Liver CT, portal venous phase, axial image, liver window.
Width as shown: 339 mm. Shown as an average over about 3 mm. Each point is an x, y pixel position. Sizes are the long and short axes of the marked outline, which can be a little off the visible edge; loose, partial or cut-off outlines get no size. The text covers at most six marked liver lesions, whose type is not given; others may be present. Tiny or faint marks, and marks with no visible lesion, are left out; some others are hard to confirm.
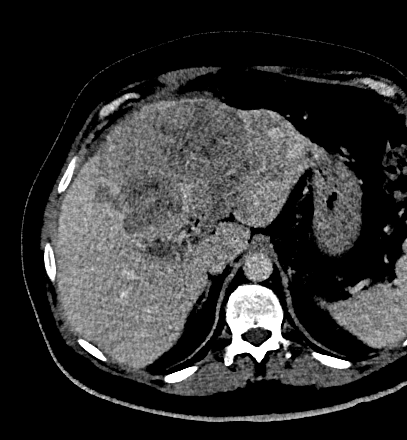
Description: Two focal liver lesions are marked on this slice. (1) Large hypoattenuating lesion in the liver, at (168, 154). (2) Hypoattenuating lesion, in the left hepatic lobe, at (309, 154). This slice passes near its upper end. Lesion 1 measures about 70 HU against about 90 HU in the liver around it.
Impression: Multiple liver lesions in both lobes.